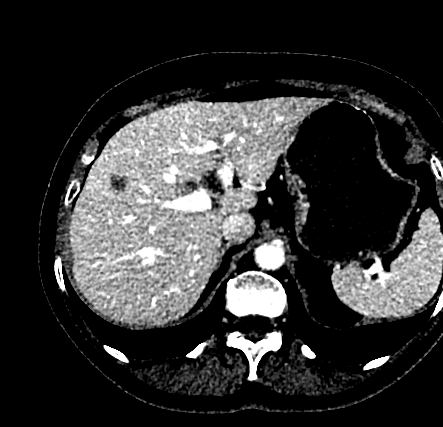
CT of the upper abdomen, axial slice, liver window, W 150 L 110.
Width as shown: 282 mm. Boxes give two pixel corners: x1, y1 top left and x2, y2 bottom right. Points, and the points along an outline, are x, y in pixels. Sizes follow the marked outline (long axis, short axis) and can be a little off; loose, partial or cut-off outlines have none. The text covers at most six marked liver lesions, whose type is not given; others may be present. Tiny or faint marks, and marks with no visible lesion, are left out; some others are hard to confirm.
{"findings": "This slice shows a round hypoattenuating lesion in the right lobe, about 11 by 10 mm.", "appearance": "It is hypoattenuating to the liver parenchyma by about 75 HU (70 versus 145 HU). It is well defined.", "position": "113,175 119,175 125,179 125,186 123,189 119,190 111,186 110,179.", "impression": "Round hypoattenuating lesion in the right lobe, up to 1.1 cm here."}